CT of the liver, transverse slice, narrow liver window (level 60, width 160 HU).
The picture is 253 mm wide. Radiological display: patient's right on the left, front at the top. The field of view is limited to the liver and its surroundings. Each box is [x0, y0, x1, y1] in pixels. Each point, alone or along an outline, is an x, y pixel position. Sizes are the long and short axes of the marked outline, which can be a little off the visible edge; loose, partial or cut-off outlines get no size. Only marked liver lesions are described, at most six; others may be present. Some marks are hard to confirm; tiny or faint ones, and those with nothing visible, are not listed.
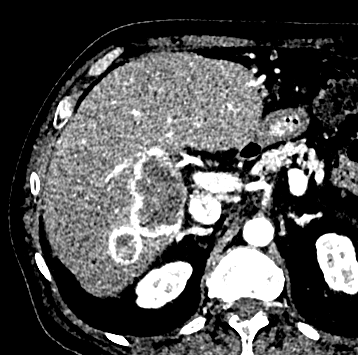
This slice shows two marked liver lesions. (1) Lesion, mostly in the right hepatic lobe, at (162, 193). (2) Almost isoattenuating focal lesion in the right hepatic lobe, toward the back, at (125, 246).